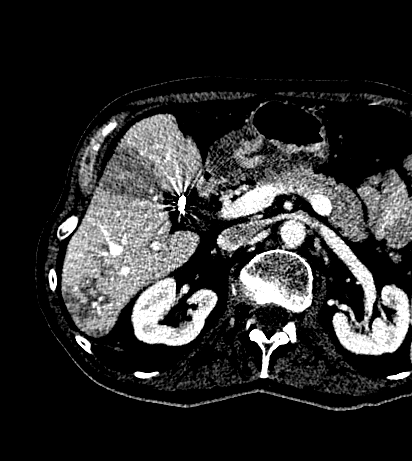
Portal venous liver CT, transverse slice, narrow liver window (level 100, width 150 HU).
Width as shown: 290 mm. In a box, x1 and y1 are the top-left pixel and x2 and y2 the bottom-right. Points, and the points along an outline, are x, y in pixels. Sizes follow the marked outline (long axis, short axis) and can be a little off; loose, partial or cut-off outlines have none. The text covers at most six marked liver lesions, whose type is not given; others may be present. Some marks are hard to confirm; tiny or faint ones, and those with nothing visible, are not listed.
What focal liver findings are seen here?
Two marked liver lesions are seen on this slice. (1) Hypoattenuating mass lesion, 43 x 34 mm, in the right lobe, within x1=102 y1=147 x2=161 y2=199. (2) Hypoattenuating mass lesion, 33 x 30 mm, in the right hepatic lobe, posteriorly, subcapsular, within x1=65 y1=280 x2=106 y2=326.
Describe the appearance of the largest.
Lesion 1 measures about 85 HU against about 120 HU in the liver around it.